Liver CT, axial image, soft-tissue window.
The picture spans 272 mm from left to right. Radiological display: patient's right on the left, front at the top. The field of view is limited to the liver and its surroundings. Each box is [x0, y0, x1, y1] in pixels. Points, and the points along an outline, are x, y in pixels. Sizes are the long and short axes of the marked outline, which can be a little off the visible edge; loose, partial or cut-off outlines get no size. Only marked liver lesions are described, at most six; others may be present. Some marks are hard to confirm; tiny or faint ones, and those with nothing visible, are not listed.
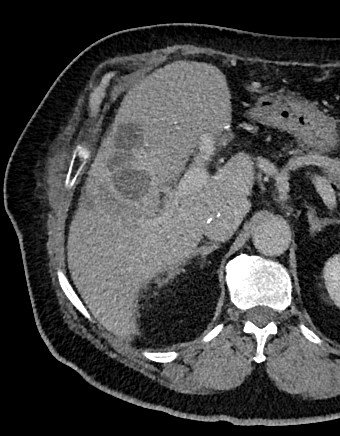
Description: This slice shows a large lobulated hypoattenuating lesion in the right hepatic lobe. This slice passes near its lower end. Its attenuation is about 20 HU; the adjacent liver is about 60 HU. It could be a cluster of lesions or two adjacent lesions that have merged. Position: (131, 183).
IMPRESSION: Large lobulated hypoattenuating lesion in the right hepatic lobe on this slice.